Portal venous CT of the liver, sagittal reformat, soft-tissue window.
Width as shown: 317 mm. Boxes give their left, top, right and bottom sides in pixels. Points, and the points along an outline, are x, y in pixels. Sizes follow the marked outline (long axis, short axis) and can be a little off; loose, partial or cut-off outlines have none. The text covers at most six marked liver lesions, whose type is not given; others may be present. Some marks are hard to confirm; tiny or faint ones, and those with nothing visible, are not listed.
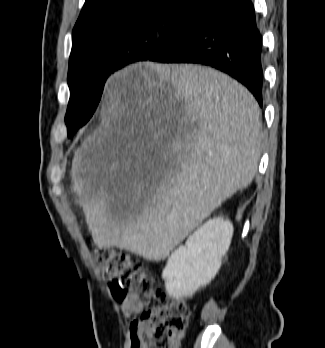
This plane shows a large poorly enhancing, hypoattenuating mass in the right hepatic lobe, subcapsular. It measures about 35 HU against about 85 HU in the liver around it. It lies at (147, 133).